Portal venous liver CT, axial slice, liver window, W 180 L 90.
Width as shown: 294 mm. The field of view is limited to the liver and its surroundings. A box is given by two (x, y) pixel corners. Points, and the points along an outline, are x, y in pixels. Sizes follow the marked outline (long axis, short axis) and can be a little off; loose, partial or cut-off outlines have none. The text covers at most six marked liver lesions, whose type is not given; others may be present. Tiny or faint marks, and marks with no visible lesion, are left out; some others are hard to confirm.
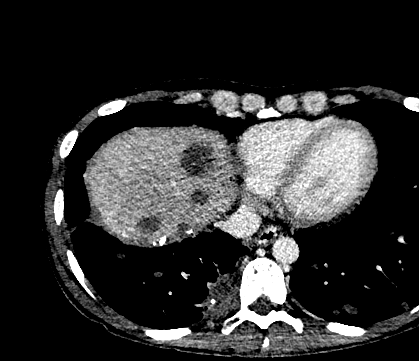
This slice shows four marked areas, which belong to three liver lesions. (1a) Rounded poorly enhancing, hypoattenuating part, in the liver, at (197, 159). This slice passes near its upper end. (1b) Ovoid poorly enhancing, hypoattenuating part, in the right liver lobe, posteriorly, at (150, 224). This slice passes near its upper end. (2) 1.3 x 1.1 cm rounded poorly enhancing, hypoattenuating lesion in the liver, within (190, 190)-(207, 204). (3) Rounded poorly enhancing, hypoattenuating lesion, in the right lobe, toward the back, at (183, 229). It is larger on the slices below. Part 1a measures about 40 HU against about 100 HU in the liver around it.